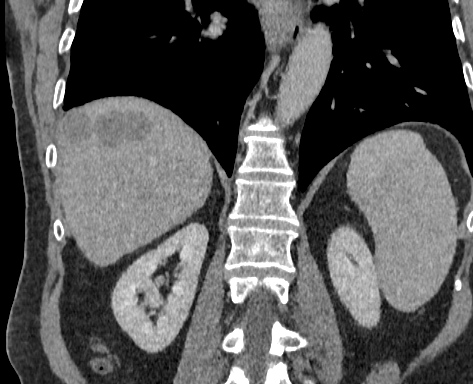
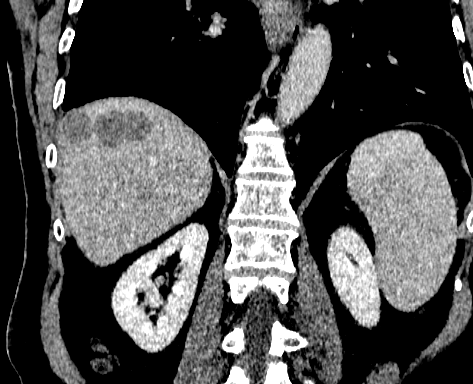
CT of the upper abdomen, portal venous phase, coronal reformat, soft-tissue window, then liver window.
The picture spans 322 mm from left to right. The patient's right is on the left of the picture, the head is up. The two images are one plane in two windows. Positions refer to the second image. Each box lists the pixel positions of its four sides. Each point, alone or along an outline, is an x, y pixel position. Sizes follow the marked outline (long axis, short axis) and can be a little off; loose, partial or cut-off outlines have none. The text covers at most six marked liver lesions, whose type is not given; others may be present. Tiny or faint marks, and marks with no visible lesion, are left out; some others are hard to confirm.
On this image: Lobulated poorly enhancing, hypoattenuating mass lesion in the right hepatic lobe, about 61 by 26 mm overall. It is hypoattenuating to the liver parenchyma by about 30 HU (55 versus 85 HU). It could be a cluster of lesions or two adjacent lesions that have merged. Position: left=63, top=110, right=151, bottom=147.
Conclusion: Lobulated poorly enhancing, hypoattenuating mass lesion in the right hepatic lobe, up to 6.1 cm here.